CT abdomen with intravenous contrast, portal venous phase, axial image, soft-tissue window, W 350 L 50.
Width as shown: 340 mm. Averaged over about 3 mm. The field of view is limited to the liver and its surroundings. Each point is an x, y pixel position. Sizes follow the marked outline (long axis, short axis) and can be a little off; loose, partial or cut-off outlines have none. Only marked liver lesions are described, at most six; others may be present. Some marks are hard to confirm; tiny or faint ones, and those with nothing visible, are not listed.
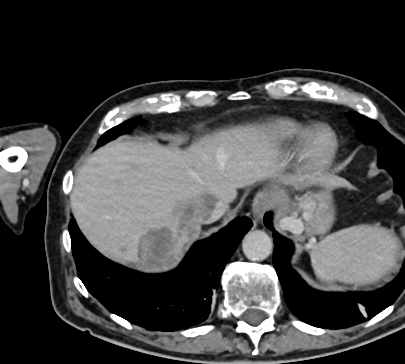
One marked liver lesion appears as at least two separate parts on this slice. (1a) 39 x 37 mm round poorly enhancing, hypoattenuating part in the right liver lobe, posteriorly, abutting the liver capsule, at (157, 249). (1b) Poorly enhancing, hypoattenuating part, 43 x 27 mm, in the liver, at (191, 213). Part 1a's attenuation is about 45 HU; the adjacent liver is about 95 HU.